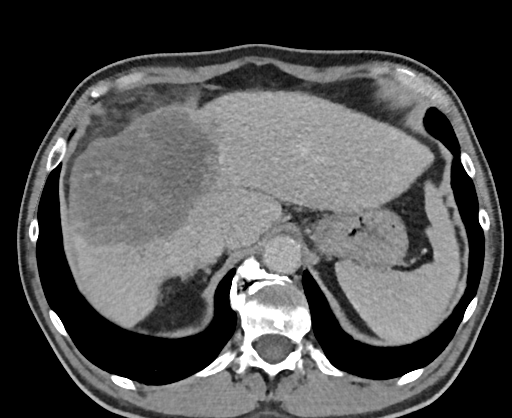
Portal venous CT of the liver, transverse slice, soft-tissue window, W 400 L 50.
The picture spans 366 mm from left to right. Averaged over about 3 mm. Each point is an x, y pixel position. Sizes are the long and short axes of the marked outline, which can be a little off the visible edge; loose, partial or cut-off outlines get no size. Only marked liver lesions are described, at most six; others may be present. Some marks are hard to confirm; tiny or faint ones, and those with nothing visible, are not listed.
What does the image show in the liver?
There is an ovoid poorly enhancing, hypoattenuating mass lesion mainly in the right lobe, measuring about 119 by 81 mm.
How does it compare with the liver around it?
Its attenuation is about 40 HU; the adjacent liver is about 90 HU.